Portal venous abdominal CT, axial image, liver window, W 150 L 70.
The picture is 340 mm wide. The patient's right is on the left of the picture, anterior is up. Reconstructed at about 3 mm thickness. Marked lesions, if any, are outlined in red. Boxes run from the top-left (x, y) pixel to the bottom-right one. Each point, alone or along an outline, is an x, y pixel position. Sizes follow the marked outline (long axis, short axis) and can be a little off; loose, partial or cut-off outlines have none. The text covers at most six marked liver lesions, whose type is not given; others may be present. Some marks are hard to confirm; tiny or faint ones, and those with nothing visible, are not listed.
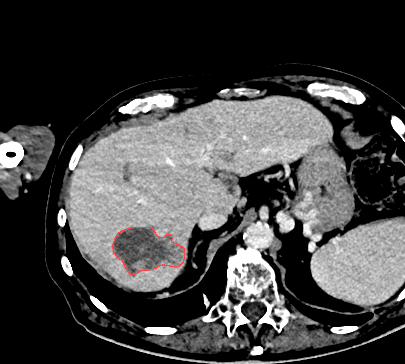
A hypoattenuating, poorly enhancing mass is seen in the right liver lobe, toward the back; it measures about 60 by 39 mm on this slice. Its attenuation is about 50 HU; the adjacent liver is about 95 HU.